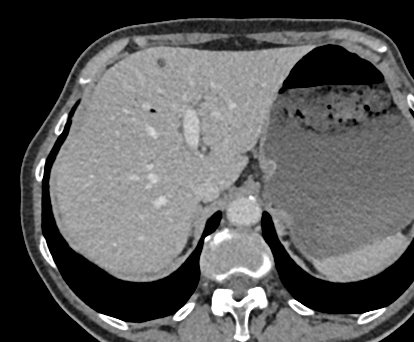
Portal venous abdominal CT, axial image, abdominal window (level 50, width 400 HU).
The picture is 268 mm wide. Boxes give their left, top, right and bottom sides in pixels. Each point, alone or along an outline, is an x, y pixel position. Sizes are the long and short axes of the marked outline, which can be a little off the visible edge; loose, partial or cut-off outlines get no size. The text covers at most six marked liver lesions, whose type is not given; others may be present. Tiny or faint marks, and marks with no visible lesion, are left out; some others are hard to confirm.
There is a hypoattenuating lesion in the liver, measuring about 6 mm. It is too small to characterize. It lies within left=157, top=59, right=165, bottom=67.